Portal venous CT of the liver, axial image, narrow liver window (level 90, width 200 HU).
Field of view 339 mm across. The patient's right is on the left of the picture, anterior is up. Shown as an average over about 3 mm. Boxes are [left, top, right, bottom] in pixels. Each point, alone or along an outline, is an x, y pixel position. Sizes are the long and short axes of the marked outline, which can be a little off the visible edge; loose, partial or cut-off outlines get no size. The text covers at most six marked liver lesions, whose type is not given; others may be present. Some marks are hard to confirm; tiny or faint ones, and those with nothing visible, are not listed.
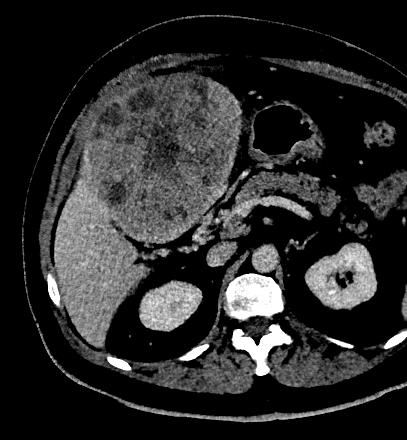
A hypoattenuating lesion is seen in the liver; it measures about 144 by 116 mm on this slice. Its attenuation is about 60 HU; the adjacent liver is about 100 HU. It enhances only in part, measuring from about 25 to 85 HU. Its edge follows 170,75 205,78 219,85 233,103 236,114 236,133 221,175 206,203 191,223 169,234 133,234 127,230 121,220 121,217 99,197 89,179 85,166 85,149 87,139 96,114 109,98 126,87 150,79.